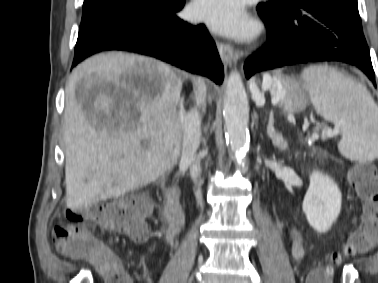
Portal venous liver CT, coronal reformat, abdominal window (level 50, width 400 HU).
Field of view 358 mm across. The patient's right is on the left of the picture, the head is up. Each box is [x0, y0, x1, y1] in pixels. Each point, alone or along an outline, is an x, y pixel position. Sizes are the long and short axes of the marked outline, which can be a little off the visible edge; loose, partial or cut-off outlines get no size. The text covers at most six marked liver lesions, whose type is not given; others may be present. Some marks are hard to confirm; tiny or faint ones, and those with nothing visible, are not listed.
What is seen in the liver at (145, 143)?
Hypoattenuating focal lesion in the right liver lobe.
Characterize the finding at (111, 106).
Lobulated hypoattenuating mass in the right hepatic lobe, about 89 by 59 mm overall. Its attenuation is about 50 HU; the adjacent liver is about 105 HU. It is partially enhancing, ranging from about 25 to 80 HU. Its outline is notched, as when neighboring lesions touch.